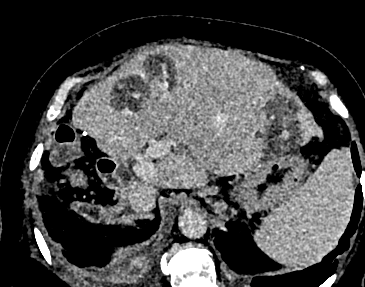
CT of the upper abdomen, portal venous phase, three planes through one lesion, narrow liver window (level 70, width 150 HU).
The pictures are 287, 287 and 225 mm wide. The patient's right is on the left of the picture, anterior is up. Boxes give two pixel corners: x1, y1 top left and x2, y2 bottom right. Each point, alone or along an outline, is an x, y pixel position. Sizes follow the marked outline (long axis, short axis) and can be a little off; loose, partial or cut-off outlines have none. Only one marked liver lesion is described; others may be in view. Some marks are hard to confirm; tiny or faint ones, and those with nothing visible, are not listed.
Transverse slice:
Ovoid hypoattenuating mass lesion in the liver, about 3.0 x 2.3 cm. It measures about 45 HU against about 80 HU in the liver around it. It is partially enhancing, ranging from about 25 to 90 HU. It lies within x1=143 y1=52 x2=175 y2=85.
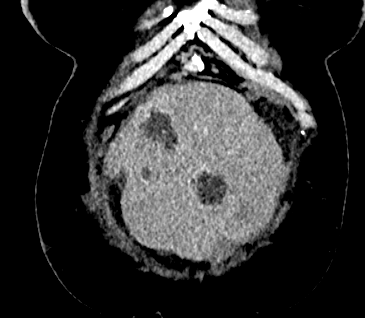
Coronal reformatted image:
3.3 x 2.4 cm. Its bounding box is x1=142 y1=112 x2=176 y2=148.
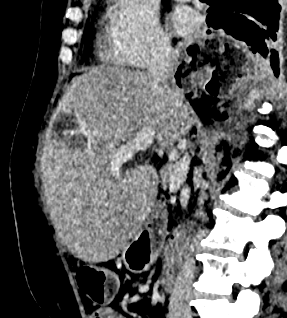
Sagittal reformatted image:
3.3 x 2.2 cm. Its bounding box is x1=52 y1=113 x2=86 y2=149.
Summary: The lesion has a longest axial diameter of 31 mm over all slices, spans 31 mm from top to bottom and holds about 9.5 mL.